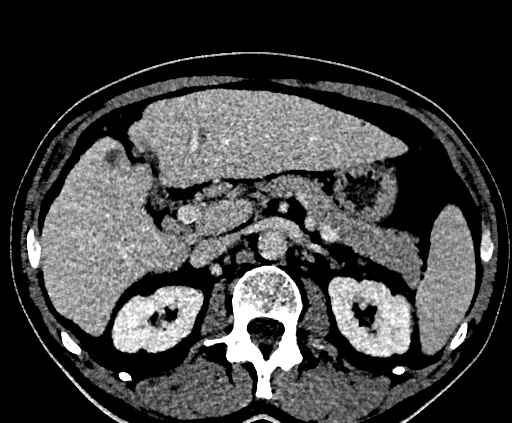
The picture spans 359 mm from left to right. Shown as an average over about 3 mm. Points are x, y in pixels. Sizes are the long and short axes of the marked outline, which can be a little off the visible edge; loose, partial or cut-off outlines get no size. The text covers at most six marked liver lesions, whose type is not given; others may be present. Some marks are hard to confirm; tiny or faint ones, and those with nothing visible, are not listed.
CT abdomen with intravenous contrast, portal venous phase, axial image, liver window.
- Findings: This slice shows a rounded poorly enhancing, hypoattenuating lesion in the right lobe, toward the front. It is larger on the slices above.
- Appearance: It is hypoattenuating to the liver parenchyma by about 45 HU (55 versus 100 HU).
- Position: (113, 159).
- Impression: Rounded poorly enhancing, hypoattenuating lesion in the right lobe.